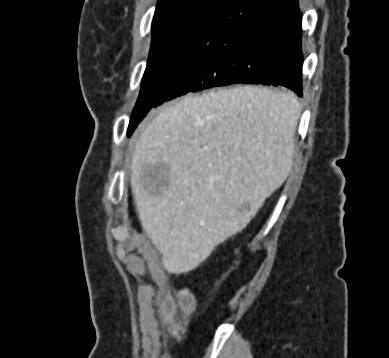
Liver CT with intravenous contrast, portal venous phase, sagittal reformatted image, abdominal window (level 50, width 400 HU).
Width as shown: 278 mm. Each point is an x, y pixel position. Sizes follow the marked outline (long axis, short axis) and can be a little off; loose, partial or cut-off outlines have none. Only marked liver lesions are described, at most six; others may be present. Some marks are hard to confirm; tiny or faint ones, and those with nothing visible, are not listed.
Findings: Two marked liver lesions are seen on this plane. (1) 27 by 26 mm round hypoattenuating lesion in the right lobe, at (153, 180). (2) Hypoattenuating lesion in the right lobe, posteriorly, at (245, 206). Only its margin lies in this plane. Lesion 1 measures about 65 HU against about 110 HU in the liver around it.
Summary: Multiple liver lesions in the right lobe, up to 2.7 cm here.